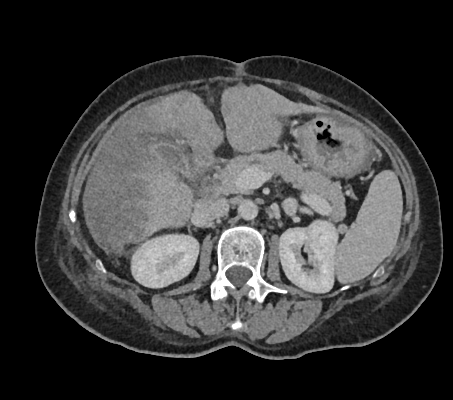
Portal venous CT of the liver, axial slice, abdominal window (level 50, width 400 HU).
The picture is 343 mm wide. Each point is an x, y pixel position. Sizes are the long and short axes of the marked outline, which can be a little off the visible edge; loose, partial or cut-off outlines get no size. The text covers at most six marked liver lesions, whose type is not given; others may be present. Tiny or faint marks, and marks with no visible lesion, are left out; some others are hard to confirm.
Description: There is a large hypoattenuating, poorly enhancing lesion in the right lobe, subcapsular. It measures about 40 HU against about 75 HU in the liver around it. Position: (116, 207).
Impression: Large hypoattenuating, poorly enhancing lesion in the right lobe on this slice.